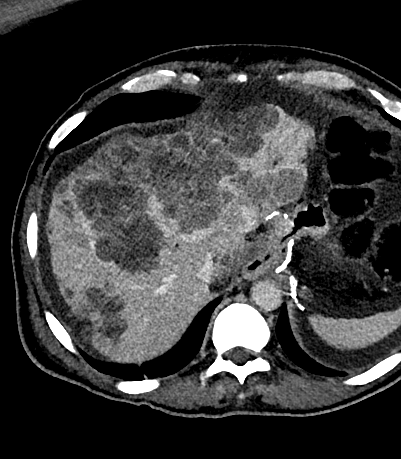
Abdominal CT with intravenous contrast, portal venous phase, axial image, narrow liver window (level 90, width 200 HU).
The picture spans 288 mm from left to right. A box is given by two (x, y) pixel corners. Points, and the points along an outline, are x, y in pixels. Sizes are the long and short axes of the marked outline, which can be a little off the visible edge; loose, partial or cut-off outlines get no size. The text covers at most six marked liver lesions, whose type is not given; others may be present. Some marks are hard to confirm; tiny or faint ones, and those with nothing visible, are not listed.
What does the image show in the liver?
This slice shows four marked areas, which belong to two liver lesions. (1a) Hypoattenuating part, 178 by 93 mm overall, in the liver, within (60, 98)-(305, 272). (2a) Hypoattenuating part, in the right lobe, posteriorly, at (97, 313). (1b) Hypoattenuating part, in the liver, at (227, 262). (2b) Hypoattenuating part, 8 by 6 mm, in the right lobe, posteriorly, within (66, 290)-(74, 298).
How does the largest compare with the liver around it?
Part 1a is hypoattenuating to the liver parenchyma by about 45 HU (60 versus 105 HU). It enhances only in part, measuring from about 30 to 90 HU. Its outline is notched, as when neighboring lesions touch.